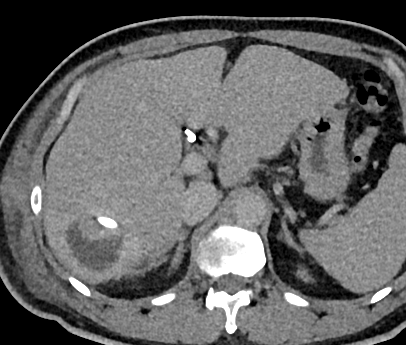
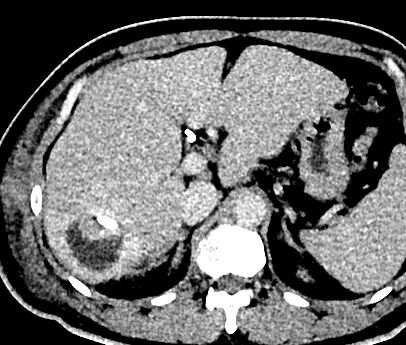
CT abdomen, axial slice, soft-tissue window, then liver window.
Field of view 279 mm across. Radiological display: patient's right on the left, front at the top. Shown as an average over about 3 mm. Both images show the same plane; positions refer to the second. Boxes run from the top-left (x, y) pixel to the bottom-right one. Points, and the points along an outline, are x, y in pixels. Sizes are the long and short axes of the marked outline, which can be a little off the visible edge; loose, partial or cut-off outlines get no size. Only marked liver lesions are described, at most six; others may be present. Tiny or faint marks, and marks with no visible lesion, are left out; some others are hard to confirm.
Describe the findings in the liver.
Hypoattenuating mass lesion in the right liver lobe, toward the back, about 4.1 x 3.1 cm.
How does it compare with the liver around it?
Its attenuation is about 25 HU; the adjacent liver is about 80 HU. Its attenuation is heterogeneous, from about 0 to 85 HU. Its margin is well defined.
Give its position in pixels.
Location on the image: (66, 221) to (121, 271).